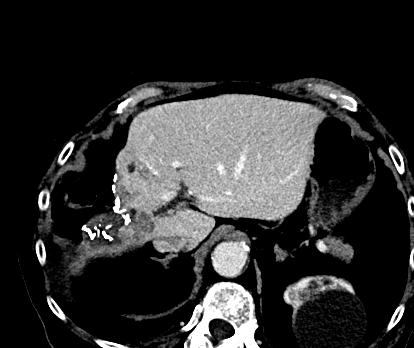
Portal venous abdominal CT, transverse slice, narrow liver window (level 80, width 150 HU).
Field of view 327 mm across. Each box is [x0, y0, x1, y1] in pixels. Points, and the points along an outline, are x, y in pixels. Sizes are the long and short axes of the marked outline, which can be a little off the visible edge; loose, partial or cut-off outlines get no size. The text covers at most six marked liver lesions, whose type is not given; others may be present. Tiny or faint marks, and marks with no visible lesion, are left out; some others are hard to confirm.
Findings: Two marked liver lesions are seen on this slice. (1) Heterogeneous lesion, in the liver, abutting the liver capsule, at (105, 227). (2) Hypoattenuating focal lesion, 7 mm, in the liver, outline 130,164 134,165 134,170 131,172 128,171 128,165. Lesion 2 is too small to characterize. A markedly hyperattenuating focus of over 500 HU lies within lesion 1 at (105, 235).
Summary: Two liver lesions on this slice.